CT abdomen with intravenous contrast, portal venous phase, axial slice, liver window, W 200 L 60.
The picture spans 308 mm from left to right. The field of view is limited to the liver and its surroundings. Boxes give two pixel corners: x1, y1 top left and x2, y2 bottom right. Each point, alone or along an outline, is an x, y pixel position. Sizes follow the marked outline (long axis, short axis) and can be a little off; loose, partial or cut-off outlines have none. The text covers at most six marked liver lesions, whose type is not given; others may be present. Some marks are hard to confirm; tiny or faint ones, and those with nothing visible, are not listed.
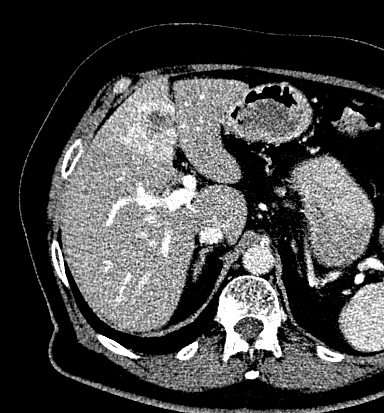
A mass with heterogeneous contrast enhancement is seen in the liver. It ranges from about 45 to 140 HU. It lies at (153, 131).